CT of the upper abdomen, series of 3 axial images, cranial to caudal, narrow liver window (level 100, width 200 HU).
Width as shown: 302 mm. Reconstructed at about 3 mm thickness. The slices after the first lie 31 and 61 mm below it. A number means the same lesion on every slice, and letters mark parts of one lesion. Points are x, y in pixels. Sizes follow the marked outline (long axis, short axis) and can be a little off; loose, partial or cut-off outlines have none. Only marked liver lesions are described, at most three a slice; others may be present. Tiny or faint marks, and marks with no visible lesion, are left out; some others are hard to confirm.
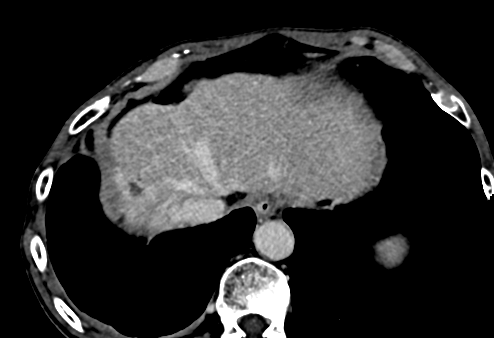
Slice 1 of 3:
(1) There is a hypoattenuating lesion in the right hepatic lobe, measuring about 1.0 x 0.6 cm. Position: (134, 190).
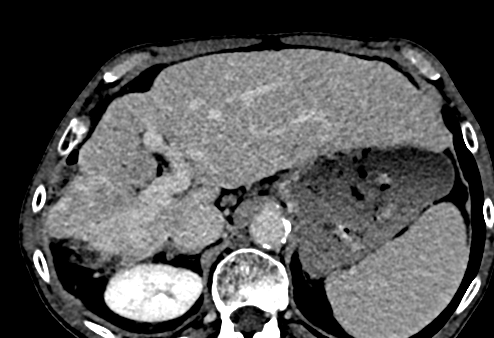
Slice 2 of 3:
No focal liver lesion is marked on this slice.
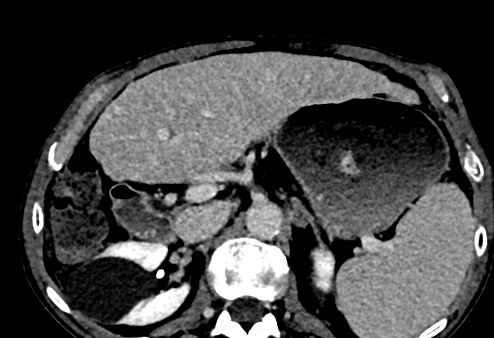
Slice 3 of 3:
No liver lesion is outlined on this slice.
IMPRESSION: These slices show one marked liver lesion in the right lobe. It is 1.2 x 0.9 x 0.8 cm in extent (transverse x anteroposterior x craniocaudal), about 0.26 mL.